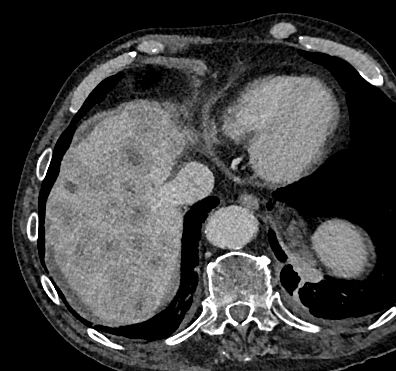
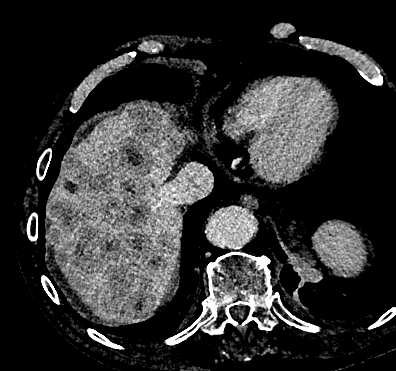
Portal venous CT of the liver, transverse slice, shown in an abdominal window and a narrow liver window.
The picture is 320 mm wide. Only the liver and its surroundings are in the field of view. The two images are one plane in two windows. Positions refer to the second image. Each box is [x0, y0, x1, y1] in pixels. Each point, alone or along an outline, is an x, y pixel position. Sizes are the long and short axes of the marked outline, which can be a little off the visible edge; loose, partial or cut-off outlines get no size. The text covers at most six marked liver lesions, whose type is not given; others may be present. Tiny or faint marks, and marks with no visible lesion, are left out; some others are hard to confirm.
One marked liver lesion appears as at least six separate parts on this slice. (1a) Large hypoattenuating part in the right hepatic lobe, at (135, 265). (1b) Lobulated hypoattenuating part, in the right liver lobe, at (130, 206). (1c) Hypoattenuating part, in the liver, at (147, 118). (1d) Rounded hypoattenuating part, 25 by 22 mm, mostly in the right hepatic lobe, outline 132,138 136,139 139,142 146,154 145,162 140,167 126,166 122,164 119,159 119,150 121,146 125,141. (1e) Hypoattenuating part, in the right liver lobe, at (96, 184). (1f) Oval hypoattenuating part, 12 by 9 mm, in the right lobe, outline 67,180 76,184 77,189 75,192 70,192 64,187 64,183. Part 1a is hypoattenuating to the liver parenchyma by about 20 HU (70 versus 90 HU). Its outline is notched, as when neighboring lesions touch.